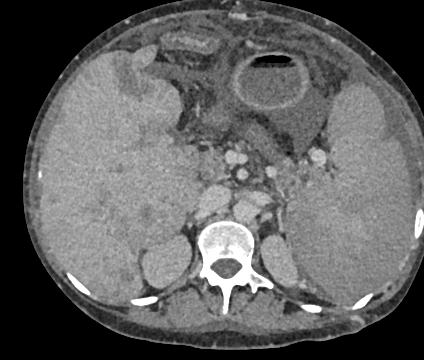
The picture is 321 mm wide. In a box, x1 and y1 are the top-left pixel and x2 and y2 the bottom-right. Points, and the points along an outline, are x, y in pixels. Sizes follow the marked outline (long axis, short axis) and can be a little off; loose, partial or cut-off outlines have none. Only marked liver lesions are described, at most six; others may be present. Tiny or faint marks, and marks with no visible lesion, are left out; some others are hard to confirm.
Portal venous liver CT, axial slice, soft-tissue window, W 400 L 50.
FINDINGS: This slice shows seven marked areas, which belong to five liver lesions. (1a) Hypoattenuating part, in the liver, at (132, 78). It is larger on the slices above. (2) Hypoattenuating lesion in the liver, at (150, 132). (3) 16 by 14 mm hypoattenuating focal lesion in the right lobe, outline 145,205 151,206 156,215 156,219 151,225 144,225 138,220 138,213 140,209. (1b) Hypoattenuating part, in the right lobe, at (101, 201). This slice passes near its lower end. (4) 14 by 11 mm hypoattenuating, poorly enhancing lesion in the right liver lobe, toward the back, outline 121,268 126,268 133,273 134,276 132,281 124,282 120,279 118,275 118,270. (1c) Hypoattenuating part, in the right liver lobe, at (120, 169). It is larger on the slices above. Part 1a is hypoattenuating to the liver parenchyma by about 45 HU (55 versus 100 HU). It enhances only in part, measuring from about 30 to 85 HU.
Conclusion: Multiple liver lesions. All are hypoattenuating to the liver.